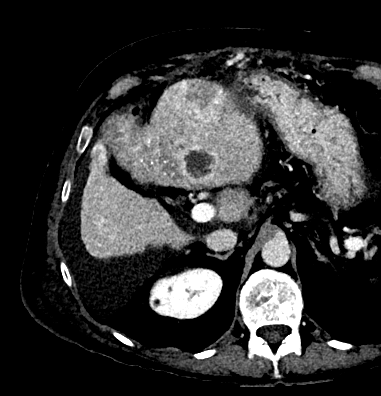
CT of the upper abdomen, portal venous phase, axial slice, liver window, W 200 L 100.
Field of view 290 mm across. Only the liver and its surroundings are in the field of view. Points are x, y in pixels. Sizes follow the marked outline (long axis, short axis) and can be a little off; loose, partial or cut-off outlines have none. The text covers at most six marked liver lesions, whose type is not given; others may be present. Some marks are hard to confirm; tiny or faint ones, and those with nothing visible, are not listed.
Description: This slice shows two marked liver lesions. (1) 2.2 x 2.1 cm rounded poorly enhancing, hypoattenuating lesion in the liver, at (198, 163). (2) 2.1 x 1.7 cm hypoattenuating focal lesion mostly in the left hepatic lobe, at (202, 95). Lesion 1 measures about 50 HU against about 120 HU in the liver around it. It is well defined.
IMPRESSION: Two liver lesions, the largest 2.2 cm on this slice.